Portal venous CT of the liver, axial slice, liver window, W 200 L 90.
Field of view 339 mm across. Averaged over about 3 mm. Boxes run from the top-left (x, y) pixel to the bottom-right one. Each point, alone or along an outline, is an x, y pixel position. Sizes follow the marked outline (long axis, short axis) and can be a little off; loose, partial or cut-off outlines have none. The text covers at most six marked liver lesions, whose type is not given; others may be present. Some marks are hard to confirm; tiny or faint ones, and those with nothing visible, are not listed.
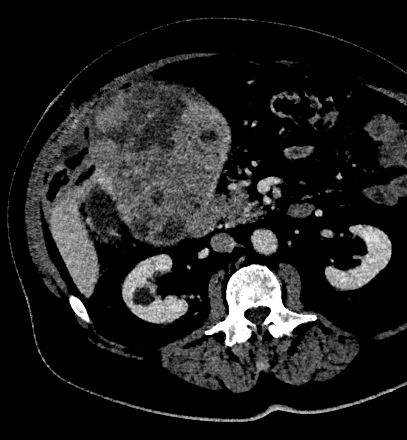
On this image: A large hypoattenuating lesion is seen in the liver. Its attenuation is about 55 HU; the adjacent liver is about 100 HU. It enhances only in part, measuring from about 20 to 85 HU. It lies at (157, 153).
Impression: Large hypoattenuating lesion in the liver on this slice.